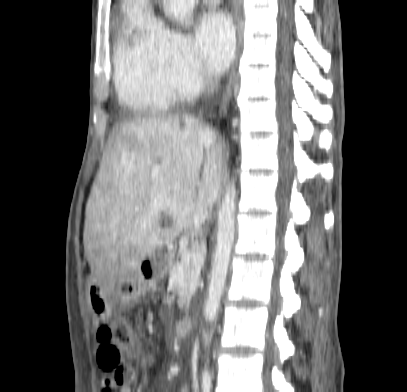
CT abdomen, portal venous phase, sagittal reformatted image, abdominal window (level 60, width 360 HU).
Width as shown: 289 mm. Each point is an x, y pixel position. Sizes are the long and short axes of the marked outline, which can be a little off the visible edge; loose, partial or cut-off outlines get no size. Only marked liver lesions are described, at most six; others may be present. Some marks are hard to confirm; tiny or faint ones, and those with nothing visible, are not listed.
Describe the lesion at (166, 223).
Hypoattenuating lesion in the liver. It measures about 80 HU against about 155 HU in the liver around it.
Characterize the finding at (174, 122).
Hypoattenuating lesion in the liver.